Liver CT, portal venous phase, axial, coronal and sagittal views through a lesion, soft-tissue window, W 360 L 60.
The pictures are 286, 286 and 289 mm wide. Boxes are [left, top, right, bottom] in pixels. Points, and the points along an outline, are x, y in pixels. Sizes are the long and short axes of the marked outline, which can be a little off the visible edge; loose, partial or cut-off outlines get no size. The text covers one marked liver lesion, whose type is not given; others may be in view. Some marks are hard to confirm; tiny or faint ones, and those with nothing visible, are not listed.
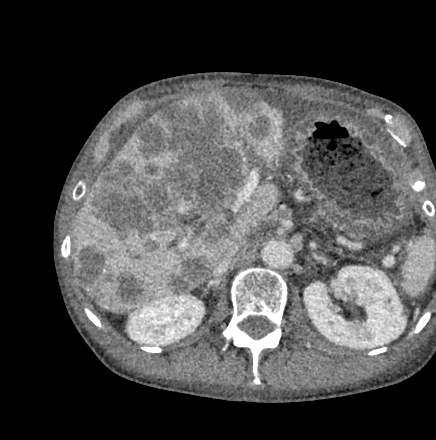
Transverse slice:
There is a poorly enhancing, hypoattenuating lesion in the right hepatic lobe, measuring about 2.5 x 1.9 cm. It is hypoattenuating to the liver parenchyma by about 65 HU (45 versus 110 HU). Its bounding box is [76, 247, 104, 283].
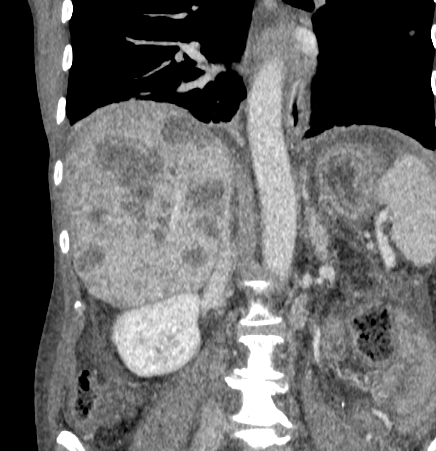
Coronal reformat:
2.1 x 1.7 cm. Position: [76, 244, 104, 272].
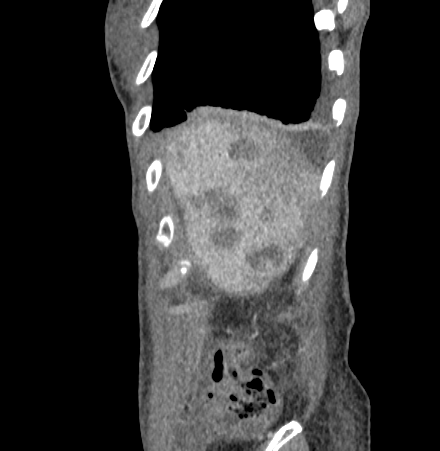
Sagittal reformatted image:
2.4 x 1.8 cm. Position: [247, 244, 283, 270].
Impression: The lesion spans 19 mm transverse, 24 mm anteroposterior and 19 mm craniocaudal, volume about 4.5 mL.